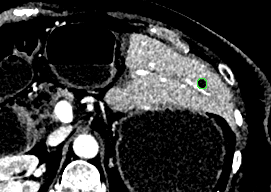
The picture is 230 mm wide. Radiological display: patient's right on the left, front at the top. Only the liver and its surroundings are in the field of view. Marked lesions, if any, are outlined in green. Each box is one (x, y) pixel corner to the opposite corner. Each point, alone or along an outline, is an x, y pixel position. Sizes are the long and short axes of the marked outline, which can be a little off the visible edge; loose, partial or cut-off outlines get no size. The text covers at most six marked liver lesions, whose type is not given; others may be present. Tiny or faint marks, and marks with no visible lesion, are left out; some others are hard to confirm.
CT of the liver, axial slice, liver window.
Description: Hypoattenuating lesion in the liver, about 8 mm.
Summary: Hypoattenuating lesion, 8 mm, in the liver.